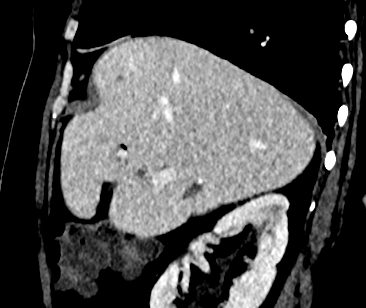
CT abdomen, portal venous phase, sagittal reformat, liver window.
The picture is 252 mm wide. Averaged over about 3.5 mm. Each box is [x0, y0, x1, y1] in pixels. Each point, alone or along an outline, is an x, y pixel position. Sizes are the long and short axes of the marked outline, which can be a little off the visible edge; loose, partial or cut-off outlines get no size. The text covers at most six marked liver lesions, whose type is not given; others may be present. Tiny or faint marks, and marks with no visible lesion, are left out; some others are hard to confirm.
FINDINGS: Ovoid hypoattenuating, poorly enhancing focal lesion in the right lobe, about 15 by 8 mm. It measures about 60 HU against about 120 HU in the liver around it. It is well defined. Position: [183, 182, 201, 197].
IMPRESSION: Ovoid hypoattenuating, poorly enhancing focal lesion in the right lobe, 1.5 cm on this plane.